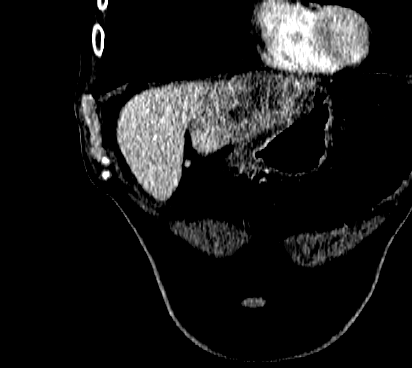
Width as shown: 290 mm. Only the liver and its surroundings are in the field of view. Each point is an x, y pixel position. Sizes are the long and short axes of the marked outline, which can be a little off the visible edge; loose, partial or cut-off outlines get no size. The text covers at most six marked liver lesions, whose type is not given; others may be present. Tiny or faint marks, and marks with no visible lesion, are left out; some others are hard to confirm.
Portal venous liver CT, coronal reconstruction, liver window.
- Findings: A hypoattenuating mass is seen in the left liver lobe; it measures about 5.4 x 3.8 cm on this plane.
- Appearance: It is hypoattenuating to the liver parenchyma by about 35 HU (65 versus 100 HU). It is partially enhancing, ranging from about 30 to 100 HU.
- Impression: Hypoattenuating mass in the left liver lobe, 5.4 cm on this plane.